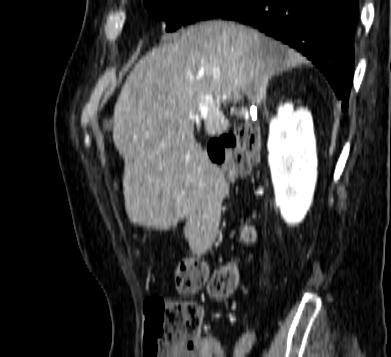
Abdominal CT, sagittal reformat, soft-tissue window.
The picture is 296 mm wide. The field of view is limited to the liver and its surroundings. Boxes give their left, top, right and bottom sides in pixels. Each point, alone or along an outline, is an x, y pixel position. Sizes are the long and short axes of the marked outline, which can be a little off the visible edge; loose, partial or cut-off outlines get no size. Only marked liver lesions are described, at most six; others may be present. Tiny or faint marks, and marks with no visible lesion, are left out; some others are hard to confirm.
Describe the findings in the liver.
Hypoattenuating lesion in the right liver lobe, subcapsular.
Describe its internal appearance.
It is hypoattenuating to the liver parenchyma by about 35 HU (30 versus 65 HU).
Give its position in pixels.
It lies at (272, 55).